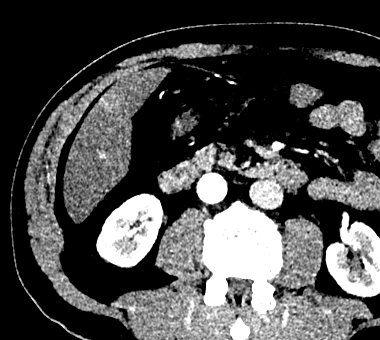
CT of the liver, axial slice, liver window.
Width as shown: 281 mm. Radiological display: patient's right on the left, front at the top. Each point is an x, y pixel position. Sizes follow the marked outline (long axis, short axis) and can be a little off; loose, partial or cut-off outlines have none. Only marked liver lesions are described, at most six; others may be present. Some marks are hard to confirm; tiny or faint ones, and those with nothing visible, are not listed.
{"findings": "Focal lesion in the right lobe, about 14 x 11 mm.", "position": "It lies at (111, 103).", "impression": "Focal lesion in the right lobe, up to 1.4 cm here."}